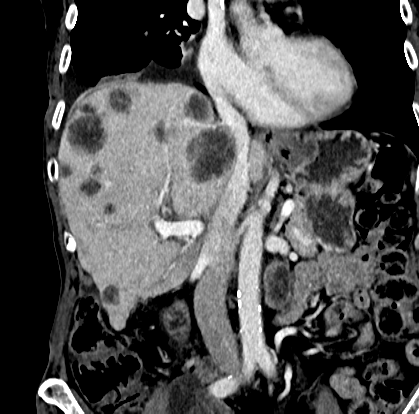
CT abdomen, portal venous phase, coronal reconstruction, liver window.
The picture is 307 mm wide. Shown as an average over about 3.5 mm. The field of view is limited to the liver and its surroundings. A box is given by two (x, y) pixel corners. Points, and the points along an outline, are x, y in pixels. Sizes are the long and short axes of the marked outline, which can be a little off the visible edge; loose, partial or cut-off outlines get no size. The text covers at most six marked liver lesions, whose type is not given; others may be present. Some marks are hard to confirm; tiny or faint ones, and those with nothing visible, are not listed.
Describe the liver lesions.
There are nine marked areas on this plane; they are parts of five liver lesions. (1a) 46 x 38 mm hypoattenuating, poorly enhancing part in the liver, within (186, 126)-(235, 182). (2a) Poorly enhancing, hypoattenuating part, 38 x 29 mm, in the right liver lobe, within (64, 104)-(105, 153). (1b) 22 x 19 mm round poorly enhancing, hypoattenuating part in the liver, within (185, 93)-(209, 122). (2b) 19 x 18 mm rounded hypoattenuating, poorly enhancing part in the right hepatic lobe, within (109, 89)-(132, 112). (2c) 22 x 14 mm hypoattenuating, poorly enhancing part in the right liver lobe, within (80, 167)-(100, 196). (3) 15 x 14 mm poorly enhancing, hypoattenuating lesion in the right liver lobe, within (102, 285)-(119, 303).
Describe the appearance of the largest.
Part 1a measures about 50 HU against about 105 HU in the liver around it.